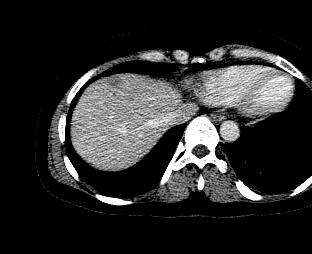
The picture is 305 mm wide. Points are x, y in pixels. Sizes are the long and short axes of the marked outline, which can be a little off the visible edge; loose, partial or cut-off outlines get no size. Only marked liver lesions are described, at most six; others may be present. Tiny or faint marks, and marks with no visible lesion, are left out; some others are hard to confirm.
Portal venous CT of the liver, transverse slice, narrow liver window (level 80, width 180 HU).
Findings: There is a hypoattenuating lesion in the right lobe, anteriorly. It is larger on the slices above. Location on the image: (116, 83).
Summary: Hypoattenuating lesion in the right lobe.